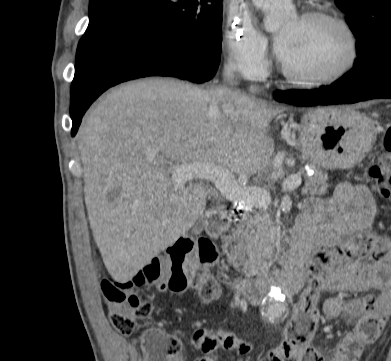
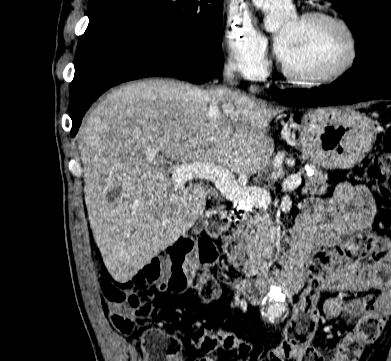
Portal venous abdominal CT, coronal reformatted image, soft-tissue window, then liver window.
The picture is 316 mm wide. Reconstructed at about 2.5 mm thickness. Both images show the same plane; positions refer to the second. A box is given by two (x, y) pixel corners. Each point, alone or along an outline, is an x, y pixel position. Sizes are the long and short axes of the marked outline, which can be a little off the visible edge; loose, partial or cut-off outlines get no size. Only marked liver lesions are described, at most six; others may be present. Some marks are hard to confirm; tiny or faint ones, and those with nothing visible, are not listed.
A hypoattenuating, poorly enhancing focal lesion is seen in the right lobe; it measures about 15 by 10 mm on this plane. It measures about 35 HU against about 80 HU in the liver around it. Its outline runs through (117, 187) (120, 188) (119, 196) (111, 202) (107, 201) (106, 193) (108, 190).